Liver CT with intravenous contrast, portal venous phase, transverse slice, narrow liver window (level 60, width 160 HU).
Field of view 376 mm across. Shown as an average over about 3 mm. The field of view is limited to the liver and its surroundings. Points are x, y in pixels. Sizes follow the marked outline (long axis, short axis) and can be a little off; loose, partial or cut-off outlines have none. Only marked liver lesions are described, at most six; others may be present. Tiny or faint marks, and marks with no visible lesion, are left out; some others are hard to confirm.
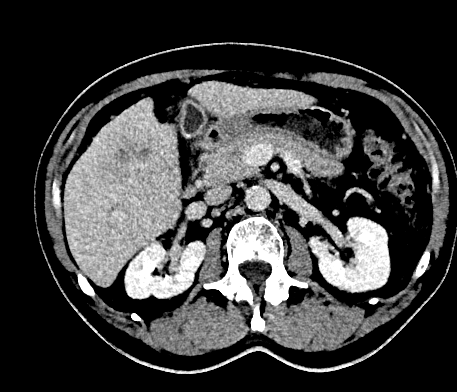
Description: There is a hypoattenuating focal lesion in the right lobe. This slice passes near its lower end. It is hypoattenuating to the liver parenchyma by about 25 HU (60 versus 85 HU). It could be a cluster of lesions or two adjacent lesions that have merged. Position: (124, 154).
Conclusion: Hypoattenuating focal lesion in the right lobe on this slice.